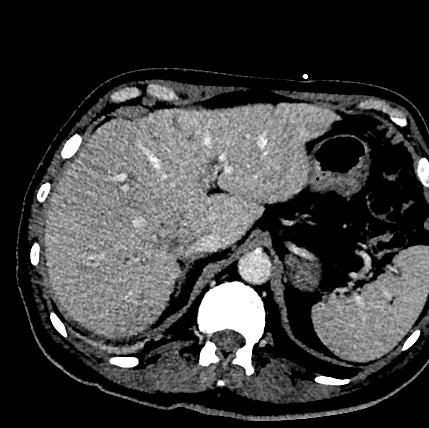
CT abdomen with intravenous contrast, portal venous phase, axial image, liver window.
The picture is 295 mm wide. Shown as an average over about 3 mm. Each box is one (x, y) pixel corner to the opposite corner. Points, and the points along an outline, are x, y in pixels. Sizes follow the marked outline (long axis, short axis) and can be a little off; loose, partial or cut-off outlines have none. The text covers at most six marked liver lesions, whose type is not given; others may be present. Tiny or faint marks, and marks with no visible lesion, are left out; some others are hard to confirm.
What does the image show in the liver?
A faintly hypoattenuating lesion is seen in the liver. This slice passes near its upper end.
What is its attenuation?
It is hypoattenuating to the liver parenchyma by about 15 HU (80 versus 95 HU).
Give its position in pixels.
Location on the image: (171, 238).